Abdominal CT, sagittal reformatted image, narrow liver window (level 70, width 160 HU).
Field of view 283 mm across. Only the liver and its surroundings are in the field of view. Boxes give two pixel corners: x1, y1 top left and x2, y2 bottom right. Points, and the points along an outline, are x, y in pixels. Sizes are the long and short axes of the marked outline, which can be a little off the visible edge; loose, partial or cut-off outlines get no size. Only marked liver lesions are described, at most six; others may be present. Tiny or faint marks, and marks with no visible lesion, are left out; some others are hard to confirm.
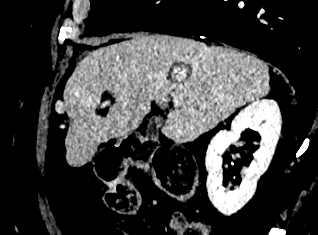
{"findings": "An ovoid nearly isoattenuating lesion is seen in the right lobe; it measures about 2.5 x 1.7 cm on this plane.", "appearance": "It measures about 90 HU against about 95 HU in the liver around it.", "position": "Its outline runs through 176,63 190,64 191,71 188,78 182,81 173,82 167,79 167,74 170,68.", "impression": "Ovoid nearly isoattenuating lesion in the right lobe, up to 2.5 cm here."}